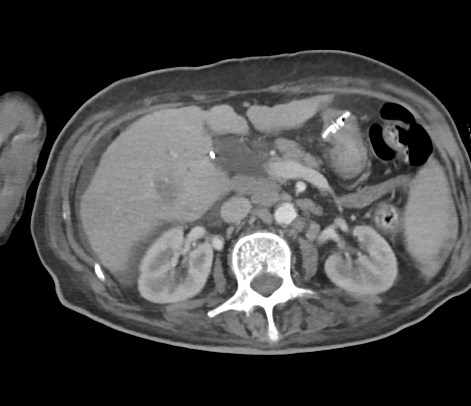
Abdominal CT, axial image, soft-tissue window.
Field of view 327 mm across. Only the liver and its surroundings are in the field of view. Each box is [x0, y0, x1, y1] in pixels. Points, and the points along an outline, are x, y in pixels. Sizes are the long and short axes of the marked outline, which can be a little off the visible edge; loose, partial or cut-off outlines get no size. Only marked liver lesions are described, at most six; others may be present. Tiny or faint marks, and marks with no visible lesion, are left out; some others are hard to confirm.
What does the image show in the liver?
Rounded hypoattenuating lesion in the right lobe, about 21 x 19 mm.
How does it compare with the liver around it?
Its attenuation is about 50 HU; the adjacent liver is about 80 HU.
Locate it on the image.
Outline: 165,175 176,177 180,180 182,185 179,197 171,204 164,203 160,199 155,189 155,179.